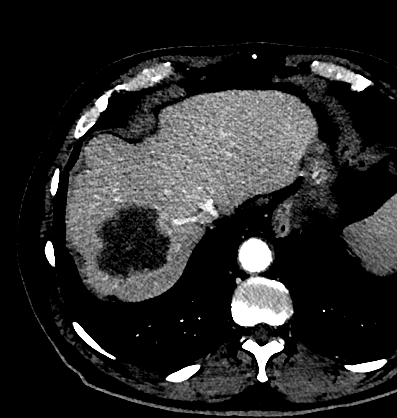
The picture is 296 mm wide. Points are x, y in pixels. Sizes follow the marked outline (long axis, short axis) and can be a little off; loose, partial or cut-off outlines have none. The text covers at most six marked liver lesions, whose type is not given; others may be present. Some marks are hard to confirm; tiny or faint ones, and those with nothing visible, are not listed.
CT of the upper abdomen, transverse slice, narrow liver window (level 90, width 150 HU).
On this image: There is a rounded hypoattenuating mass in the right liver lobe, measuring about 61 x 53 mm. It measures about 25 HU against about 90 HU in the liver around it.
IMPRESSION: Rounded hypoattenuating mass, 6.1 cm, in the right liver lobe.